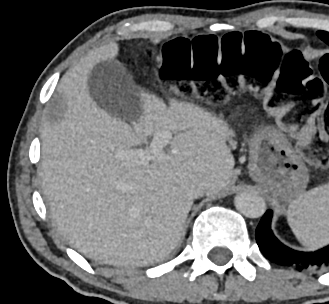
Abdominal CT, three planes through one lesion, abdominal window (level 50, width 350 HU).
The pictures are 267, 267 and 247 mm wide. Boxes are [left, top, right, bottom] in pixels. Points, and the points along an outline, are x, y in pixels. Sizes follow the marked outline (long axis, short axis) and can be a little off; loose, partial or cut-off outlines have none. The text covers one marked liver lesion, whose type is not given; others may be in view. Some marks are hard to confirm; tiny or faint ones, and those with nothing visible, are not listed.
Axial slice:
An oval hypoattenuating lesion is seen in the right hepatic lobe; it measures about 26 by 17 mm on this slice. It measures about 45 HU against about 90 HU in the liver around it. Outline: 56,94 62,94 65,97 67,110 62,120 57,123 50,123 45,117 45,110 49,102.
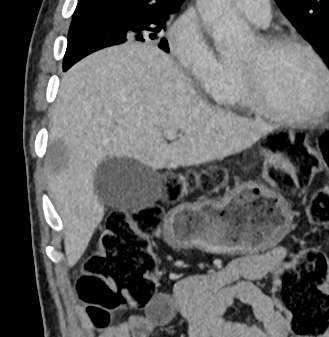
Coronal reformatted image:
29 by 18 mm. Outline: 55,140 62,140 67,146 68,160 64,168 58,173 50,173 46,168 46,159 49,146.
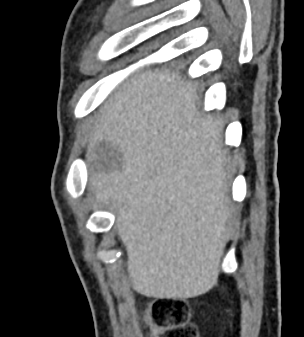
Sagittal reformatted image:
30 by 25 mm. Outline: 103,139 108,140 109,142 118,146 118,148 121,151 123,155 123,164 120,170 111,171 110,173 104,173 103,171 100,171 96,168 94,163 95,145 100,140.
Impression: The lesion has a longest axial diameter of 26 mm over all slices, spans 29 mm from top to bottom and holds about 7 mL.